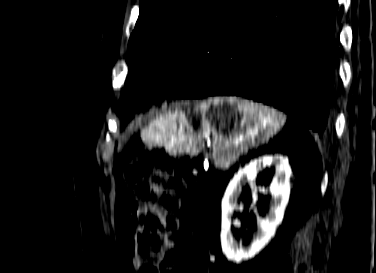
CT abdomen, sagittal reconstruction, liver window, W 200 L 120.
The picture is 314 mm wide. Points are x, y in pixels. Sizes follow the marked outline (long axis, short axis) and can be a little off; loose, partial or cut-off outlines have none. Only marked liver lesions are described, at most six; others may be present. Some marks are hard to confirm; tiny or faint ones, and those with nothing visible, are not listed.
FINDINGS: This plane shows a hypoattenuating lesion in the liver, about 34 x 27 mm. It is hypoattenuating to the liver parenchyma by about 70 HU (60 versus 130 HU).
Impression: Hypoattenuating lesion in the liver, 3.4 cm on this plane.